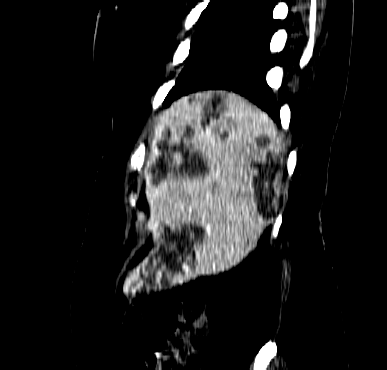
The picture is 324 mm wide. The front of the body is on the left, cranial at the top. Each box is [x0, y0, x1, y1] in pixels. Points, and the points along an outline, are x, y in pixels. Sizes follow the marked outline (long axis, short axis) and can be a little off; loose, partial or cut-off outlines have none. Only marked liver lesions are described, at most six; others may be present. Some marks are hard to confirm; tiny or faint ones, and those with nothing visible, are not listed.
Abdominal CT, sagittal reconstruction, liver window.
This plane shows at least six marked liver lesions. (1) Large lobulated hypoattenuating lesion, in the right liver lobe, abutting the liver capsule, at (174, 251). (2) Hypoattenuating mass lesion in the right hepatic lobe, 60 by 50 mm overall, outline 187,125 193,128 191,142 207,158 208,175 205,178 163,178 154,187 151,184 151,167 154,163 158,140 162,136 162,128 169,128 171,139 176,143. (3) Hypoattenuating lesion, 57 by 29 mm, in the right liver lobe, posteriorly, outline 267,155 283,155 284,166 281,173 281,178 284,185 284,190 283,193 281,194 275,214 273,215 273,217 269,217 268,220 265,220 264,217 261,217 261,215 258,214 251,193 252,170 250,166 250,161 264,161. (4) 30 by 18 mm hypoattenuating mass in the right lobe, outline 212,95 220,95 220,97 224,101 225,109 223,110 219,118 217,118 216,121 213,122 213,124 210,124 209,127 203,127 202,107 205,101 207,101 208,98 211,98. (5) 13 by 11 mm hypoattenuating lesion in the right liver lobe, toward the back, outline 260,134 265,134 265,136 268,137 267,145 265,145 264,148 260,148 260,146 257,145 256,142 256,137 259,137. (6) 7 mm hypoattenuating lesion in the right lobe, outline 222,131 226,131 227,134 227,136 224,137 224,139 221,136. At this size, lesion 6 is too small to characterize. Lesion 1 is hypoattenuating to the liver parenchyma by about 55 HU (45 versus 100 HU). Its attenuation is heterogeneous, from about 15 to 95 HU. It could be a cluster of lesions or two adjacent lesions that have merged.